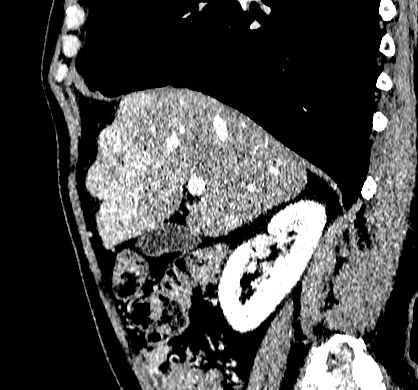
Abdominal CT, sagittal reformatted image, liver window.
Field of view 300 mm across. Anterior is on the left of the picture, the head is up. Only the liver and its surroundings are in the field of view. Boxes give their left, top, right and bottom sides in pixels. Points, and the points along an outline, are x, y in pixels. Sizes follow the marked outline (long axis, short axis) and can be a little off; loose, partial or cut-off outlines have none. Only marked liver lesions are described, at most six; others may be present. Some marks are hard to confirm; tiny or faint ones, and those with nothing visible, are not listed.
This plane shows a lesion mainly in the left lobe, subcapsular. It may consist of adjoining lesions. Position: (100, 179).